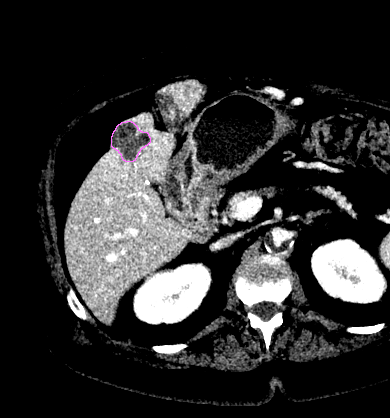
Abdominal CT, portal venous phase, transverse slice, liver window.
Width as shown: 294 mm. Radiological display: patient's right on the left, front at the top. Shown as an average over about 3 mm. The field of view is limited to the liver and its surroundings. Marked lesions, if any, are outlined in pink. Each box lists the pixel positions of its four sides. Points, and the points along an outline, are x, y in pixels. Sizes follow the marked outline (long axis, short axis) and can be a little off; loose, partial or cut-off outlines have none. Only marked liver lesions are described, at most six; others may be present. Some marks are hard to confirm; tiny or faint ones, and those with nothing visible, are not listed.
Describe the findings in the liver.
A hypoattenuating, poorly enhancing focal lesion is seen in the right hepatic lobe, anteriorly, subcapsular; it measures about 2.9 x 2.9 cm on this slice.
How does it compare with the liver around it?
It is hypoattenuating to the liver parenchyma by about 75 HU (50 versus 125 HU). Its margin is well defined.